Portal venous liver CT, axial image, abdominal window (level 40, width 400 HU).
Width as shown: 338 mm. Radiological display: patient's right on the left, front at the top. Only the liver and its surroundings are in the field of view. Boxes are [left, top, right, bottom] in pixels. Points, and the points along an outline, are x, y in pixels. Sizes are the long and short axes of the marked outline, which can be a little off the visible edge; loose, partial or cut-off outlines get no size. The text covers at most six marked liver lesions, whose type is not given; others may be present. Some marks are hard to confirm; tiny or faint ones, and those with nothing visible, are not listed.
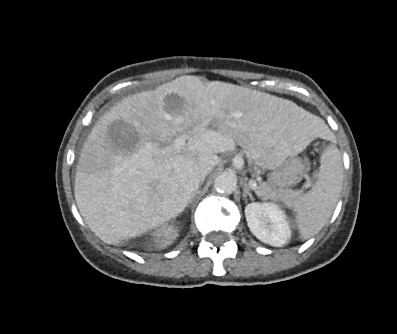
At least two marked liver lesions are seen on this slice. (1) Rounded poorly enhancing, hypoattenuating mass lesion, 33 x 31 mm, in the right hepatic lobe, outline 120,119 133,125 138,132 140,138 140,143 137,150 128,155 112,154 106,147 107,126 112,121. (2) Rounded hypoattenuating, poorly enhancing focal lesion, 21 x 18 mm, in the liver, outline 171,93 175,93 185,100 186,108 181,114 170,114 164,109 164,98 166,95. Lesion 1 measures about 50 HU against about 100 HU in the liver around it.